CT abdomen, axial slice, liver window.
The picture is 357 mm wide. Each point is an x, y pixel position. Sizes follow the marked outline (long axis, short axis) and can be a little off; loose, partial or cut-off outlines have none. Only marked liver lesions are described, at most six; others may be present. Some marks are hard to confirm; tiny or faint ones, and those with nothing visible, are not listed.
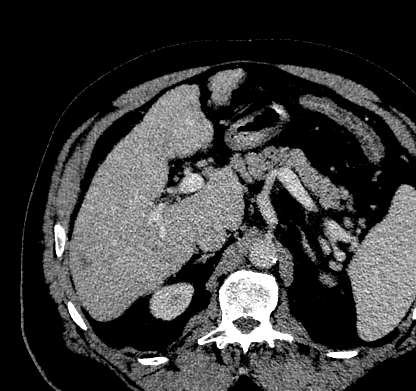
Description: This slice shows a hypoattenuating lesion in the right liver lobe, toward the back. Location on the image: (85, 261).
Conclusion: Hypoattenuating lesion in the right liver lobe on this slice.